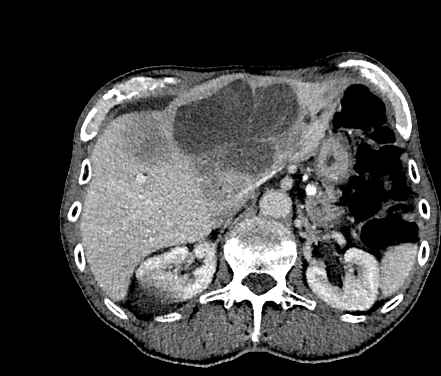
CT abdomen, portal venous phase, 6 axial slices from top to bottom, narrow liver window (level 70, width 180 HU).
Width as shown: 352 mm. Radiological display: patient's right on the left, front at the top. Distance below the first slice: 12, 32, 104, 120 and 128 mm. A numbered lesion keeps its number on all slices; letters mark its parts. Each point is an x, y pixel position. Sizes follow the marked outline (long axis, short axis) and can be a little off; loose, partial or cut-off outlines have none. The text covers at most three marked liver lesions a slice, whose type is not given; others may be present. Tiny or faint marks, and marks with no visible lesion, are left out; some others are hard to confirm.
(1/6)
(1) There is a lobulated hypoattenuating, poorly enhancing mass in the liver, measuring about 14.4 x 8.5 cm overall. It measures about 45 HU against about 90 HU in the liver around it. It could be a cluster of lesions or two adjacent lesions that have merged.
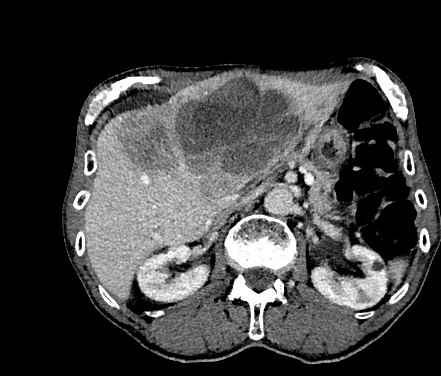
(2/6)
(1) This slice shows a lobulated hypoattenuating, poorly enhancing mass in the liver, about 15.0 x 9.1 cm overall. Its attenuation is about 50 HU; the adjacent liver is about 90 HU. It may consist of adjoining lesions.
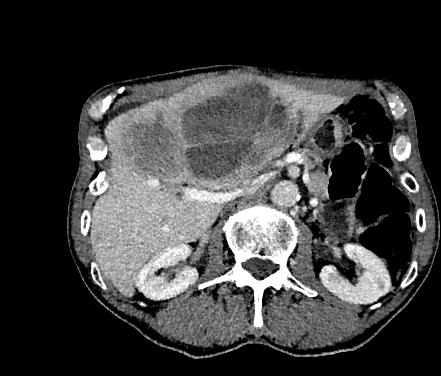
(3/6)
(1) There is a large lobulated poorly enhancing, hypoattenuating mass in the liver. It is hypoattenuating to the liver parenchyma by about 35 HU (50 versus 85 HU). It could be a cluster of lesions or two adjacent lesions that have merged. It lies at (220, 135).
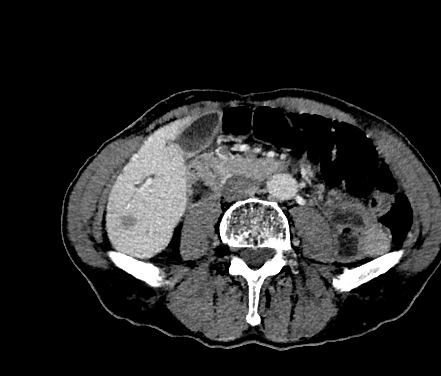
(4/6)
(2) A round hypoattenuating lesion is seen in the right hepatic lobe; it measures about 1.2 x 1.2 cm on this slice. It is hypoattenuating to the liver parenchyma by about 35 HU (70 versus 105 HU). Location on the image: (128, 221).
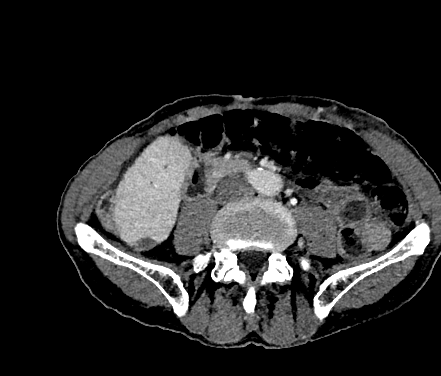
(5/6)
(3) An ovoid hypoattenuating focal lesion is seen in the right hepatic lobe, toward the back, subcapsular; it measures about 1.3 x 1.0 cm on this slice. It is hypoattenuating to the liver parenchyma by about 60 HU (40 versus 100 HU). It is well circumscribed. Position: (147, 243).
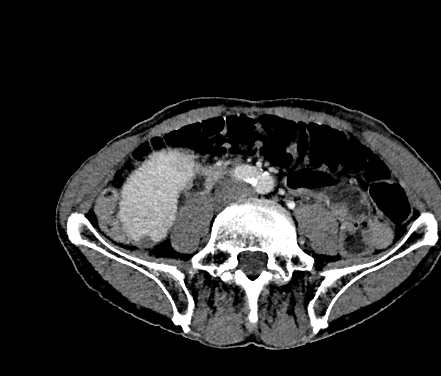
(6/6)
(3) There is a round hypoattenuating, poorly enhancing focal lesion in the right liver lobe, toward the back, measuring about 1.1 x 1.0 cm. It measures about 45 HU against about 100 HU in the liver around it. Position: (145, 242).
Summary: Three marked liver lesions are seen on these slices in both lobes.